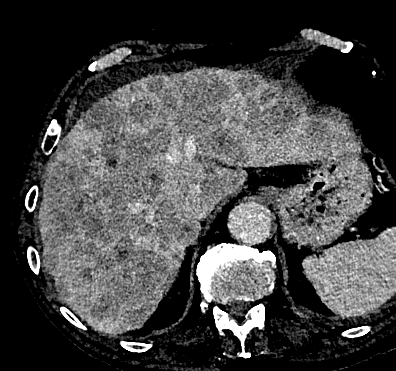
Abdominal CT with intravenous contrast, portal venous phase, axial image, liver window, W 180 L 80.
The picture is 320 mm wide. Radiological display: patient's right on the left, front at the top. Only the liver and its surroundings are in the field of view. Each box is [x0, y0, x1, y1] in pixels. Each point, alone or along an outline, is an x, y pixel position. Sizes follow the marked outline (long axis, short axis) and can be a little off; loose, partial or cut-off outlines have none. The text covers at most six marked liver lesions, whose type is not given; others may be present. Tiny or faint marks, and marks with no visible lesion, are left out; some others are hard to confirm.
Findings: This slice shows at least nine marked areas that join into one lesion outside it. (1a) Large faintly hypoattenuating part, mostly in the right hepatic lobe, at (129, 272). (1b) Large hypoattenuating part, in the liver, at (200, 99). (1c) Hypoattenuating part, mainly in the left lobe, at (218, 145). (1d) Hypoattenuating part, in the left hepatic lobe, at (277, 106). (1e) Mildly hypoattenuating part in the right lobe, at (72, 173). (1f) 1.9 x 1.3 cm ovoid hypoattenuating part in the left liver lobe, outline 249,71 253,72 256,75 257,82 251,90 247,92 242,92 238,87 239,80. Part 1a is hypoattenuating to the liver parenchyma by about 15 HU (70 versus 85 HU). It could be a cluster of lesions or two adjacent lesions that have merged.